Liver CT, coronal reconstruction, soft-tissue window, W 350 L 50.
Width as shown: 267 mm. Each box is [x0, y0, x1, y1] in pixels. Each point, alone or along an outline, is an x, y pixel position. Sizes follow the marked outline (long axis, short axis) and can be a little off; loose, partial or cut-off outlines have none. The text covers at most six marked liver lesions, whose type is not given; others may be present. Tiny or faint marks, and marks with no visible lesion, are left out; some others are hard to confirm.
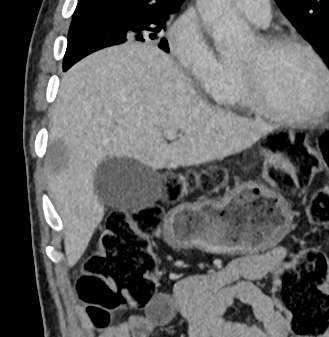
On this image: This plane shows an oval hypoattenuating lesion in the right liver lobe, about 29 x 18 mm. It is hypoattenuating to the liver parenchyma by about 40 HU (50 versus 90 HU). Its edge follows 55,140 62,140 67,146 68,160 64,168 58,173 50,173 46,168 46,159 49,146.
Impression: Oval hypoattenuating lesion, 2.9 cm, in the right liver lobe.